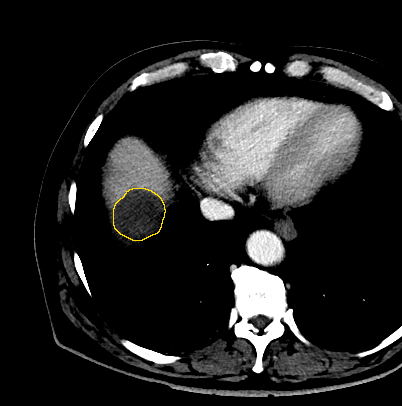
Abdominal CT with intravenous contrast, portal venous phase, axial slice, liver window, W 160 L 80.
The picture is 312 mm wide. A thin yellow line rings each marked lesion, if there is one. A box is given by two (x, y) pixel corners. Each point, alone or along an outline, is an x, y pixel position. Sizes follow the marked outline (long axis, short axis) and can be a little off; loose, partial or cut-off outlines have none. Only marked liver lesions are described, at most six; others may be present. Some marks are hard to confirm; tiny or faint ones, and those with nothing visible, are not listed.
- Findings: There is a round hypoattenuating lesion in the right hepatic lobe, abutting the liver capsule, measuring about 42 x 39 mm.
- Appearance: It measures about 25 HU against about 85 HU in the liver around it.
- Impression: Round hypoattenuating lesion, 4.2 cm, in the right hepatic lobe.